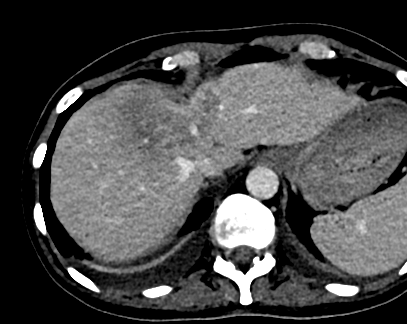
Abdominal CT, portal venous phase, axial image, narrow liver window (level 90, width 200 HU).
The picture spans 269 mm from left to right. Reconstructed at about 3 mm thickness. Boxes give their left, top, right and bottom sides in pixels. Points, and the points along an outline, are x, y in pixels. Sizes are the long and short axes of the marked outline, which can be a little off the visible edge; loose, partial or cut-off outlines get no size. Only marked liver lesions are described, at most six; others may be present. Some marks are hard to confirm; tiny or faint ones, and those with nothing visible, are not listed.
This slice shows a large slightly hypoattenuating mass in the liver. It measures about 80 HU against about 95 HU in the liver around it. It may consist of adjoining lesions. It lies at (146, 124).